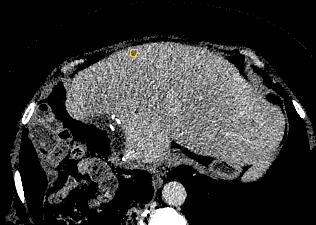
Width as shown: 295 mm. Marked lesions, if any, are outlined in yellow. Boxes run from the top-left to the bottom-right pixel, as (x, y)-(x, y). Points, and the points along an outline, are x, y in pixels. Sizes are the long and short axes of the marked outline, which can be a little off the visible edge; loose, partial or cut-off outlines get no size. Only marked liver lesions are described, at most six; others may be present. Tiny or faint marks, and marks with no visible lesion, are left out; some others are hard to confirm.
CT of the liver, portal venous phase, axial slice, narrow liver window (level 80, width 180 HU).
Hypoattenuating focal lesion in the liver, about 0.6 cm.